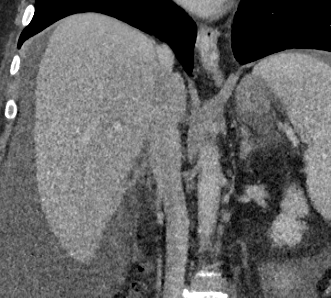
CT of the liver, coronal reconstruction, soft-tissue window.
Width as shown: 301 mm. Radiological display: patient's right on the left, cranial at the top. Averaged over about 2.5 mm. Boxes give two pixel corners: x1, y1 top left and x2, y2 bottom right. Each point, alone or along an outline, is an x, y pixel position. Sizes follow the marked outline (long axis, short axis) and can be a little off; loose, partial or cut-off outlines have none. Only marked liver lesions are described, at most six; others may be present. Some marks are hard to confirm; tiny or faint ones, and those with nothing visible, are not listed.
{"findings": "No marked lesion here."}